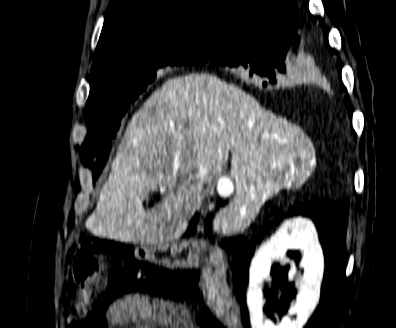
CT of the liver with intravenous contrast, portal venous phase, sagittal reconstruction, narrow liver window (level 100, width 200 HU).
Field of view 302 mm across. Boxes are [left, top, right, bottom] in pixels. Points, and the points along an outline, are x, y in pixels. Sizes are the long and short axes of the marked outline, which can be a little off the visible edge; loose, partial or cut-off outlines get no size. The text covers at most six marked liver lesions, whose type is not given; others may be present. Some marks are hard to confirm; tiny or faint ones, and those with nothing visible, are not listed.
Findings: Large lobulated heterogeneously enhancing lesion mostly in the right hepatic lobe. It ranges from about 85 to 145 HU. Its outline is notched, as when neighboring lesions touch. It lies at (167, 144).
IMPRESSION: Large lobulated heterogeneously enhancing lesion mostly in the right hepatic lobe on this plane.